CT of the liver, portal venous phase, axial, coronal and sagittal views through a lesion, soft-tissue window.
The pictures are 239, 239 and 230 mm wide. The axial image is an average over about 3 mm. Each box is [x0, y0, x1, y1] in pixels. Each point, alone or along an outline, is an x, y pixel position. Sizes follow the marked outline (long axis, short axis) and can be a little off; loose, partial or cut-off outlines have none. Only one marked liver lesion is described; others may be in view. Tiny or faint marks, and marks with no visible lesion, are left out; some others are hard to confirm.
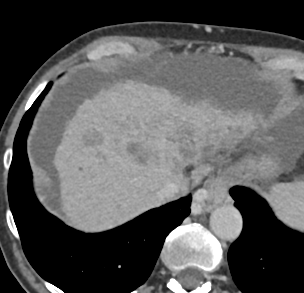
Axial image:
There is a hypoattenuating focal lesion in the right liver lobe, measuring about 18 x 14 mm. Its attenuation is about 65 HU; the adjacent liver is about 90 HU. Its outline runs through 90,129 94,129 101,134 103,138 101,144 97,146 89,146 84,144 82,136 87,130.
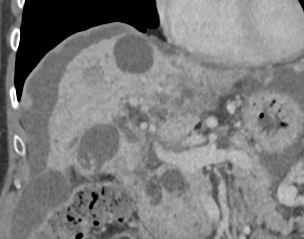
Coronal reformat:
19 x 17 mm. Its edge follows 93,64 98,64 101,66 103,71 103,77 101,81 95,84 94,86 88,86 82,77 82,71 83,69.
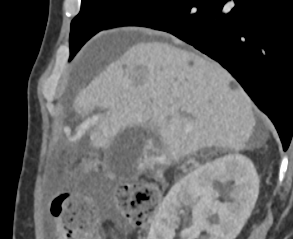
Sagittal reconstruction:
22 x 18 mm. Outline: 125,64 140,64 146,66 147,74 145,81 142,84 139,84 138,86 133,86 128,71 123,68 123,65.
Conclusion: The lesion is 1.7 x 2.0 x 2.0 cm in extent (transverse x anteroposterior x craniocaudal), about 2.7 mL.